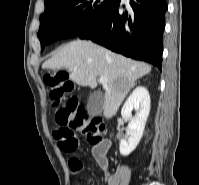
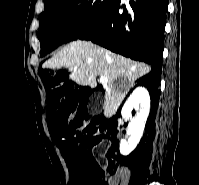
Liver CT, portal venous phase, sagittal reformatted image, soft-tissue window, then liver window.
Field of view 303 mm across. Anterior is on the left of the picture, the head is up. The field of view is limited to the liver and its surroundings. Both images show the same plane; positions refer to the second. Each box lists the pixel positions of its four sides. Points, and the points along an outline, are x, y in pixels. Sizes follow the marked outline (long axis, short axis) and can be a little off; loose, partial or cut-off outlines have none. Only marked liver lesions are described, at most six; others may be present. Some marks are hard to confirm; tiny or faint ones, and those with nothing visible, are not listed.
Findings: This plane shows a round hypoattenuating mass lesion in the right liver lobe, about 32 by 27 mm. It measures about 75 HU against about 110 HU in the liver around it. It lies within left=112, top=75, right=131, bottom=94.
Impression: Round hypoattenuating mass lesion in the right liver lobe, up to 3.2 cm here.